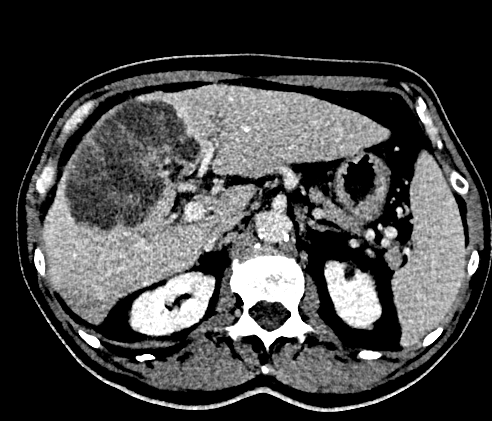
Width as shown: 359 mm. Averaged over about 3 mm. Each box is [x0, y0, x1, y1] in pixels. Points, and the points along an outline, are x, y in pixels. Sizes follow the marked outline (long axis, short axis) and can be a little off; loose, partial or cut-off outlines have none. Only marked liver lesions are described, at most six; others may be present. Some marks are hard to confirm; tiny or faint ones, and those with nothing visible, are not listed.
CT abdomen with intravenous contrast, portal venous phase, transverse slice, liver window, W 150 L 70.
A poorly enhancing, hypoattenuating lesion is seen mostly in the right hepatic lobe; it measures about 109 by 70 mm on this slice. It measures about 35 HU against about 95 HU in the liver around it. It lies within [66, 101, 199, 230].